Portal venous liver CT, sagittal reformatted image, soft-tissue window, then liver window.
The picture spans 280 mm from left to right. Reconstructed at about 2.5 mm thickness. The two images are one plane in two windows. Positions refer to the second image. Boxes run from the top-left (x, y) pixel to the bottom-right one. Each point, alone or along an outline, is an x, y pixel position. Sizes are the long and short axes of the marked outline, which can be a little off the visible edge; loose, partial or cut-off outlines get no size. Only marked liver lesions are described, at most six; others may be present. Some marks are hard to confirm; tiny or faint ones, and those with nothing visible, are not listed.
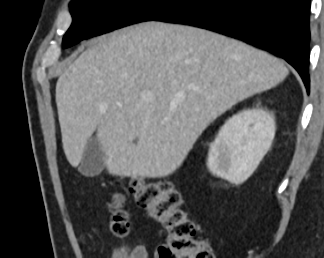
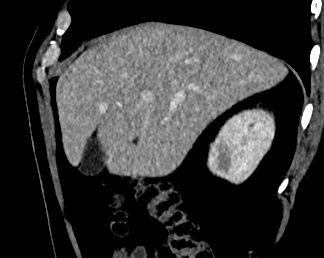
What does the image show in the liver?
There is a hypoattenuating lesion in the right liver lobe, measuring about 6 mm. It is too small to characterize.
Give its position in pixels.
Outline: 135,138 137,138 138,140 136,143 133,143 132,140.